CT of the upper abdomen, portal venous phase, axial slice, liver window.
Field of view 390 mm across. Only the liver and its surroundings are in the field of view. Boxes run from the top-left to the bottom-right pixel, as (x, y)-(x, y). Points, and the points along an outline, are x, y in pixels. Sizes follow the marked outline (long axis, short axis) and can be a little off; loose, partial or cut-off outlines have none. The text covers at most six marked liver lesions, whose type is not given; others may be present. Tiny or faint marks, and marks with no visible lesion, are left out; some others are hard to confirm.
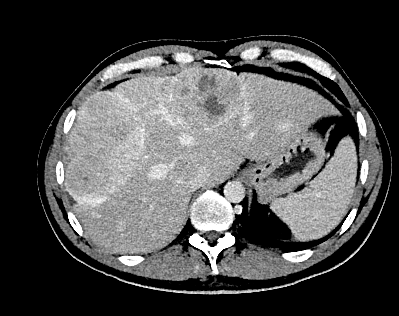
At least two marked liver lesions are seen on this slice. (1) 111 x 78 mm faintly hyperattenuating lesion mostly in the right hepatic lobe, outline (101, 92) (117, 92) (123, 94) (135, 101) (140, 106) (147, 121) (147, 155) (141, 172) (135, 181) (122, 194) (111, 199) (88, 201) (77, 196) (69, 185) (67, 173) (67, 152) (70, 135) (78, 112) (89, 98). (2) 66 x 56 mm round mildly hypoattenuating mass mainly in the left lobe, outline (205, 71) (223, 72) (228, 75) (233, 76) (238, 82) (239, 91) (237, 97) (227, 106) (225, 112) (222, 115) (219, 116) (212, 124) (208, 126) (196, 128) (189, 125) (183, 119) (175, 100) (175, 97) (173, 93) (173, 87) (179, 77) (186, 76) (191, 78) (196, 78). Lesion 1 is hyperattenuating to the liver parenchyma by about 10 HU (90 versus 80 HU).